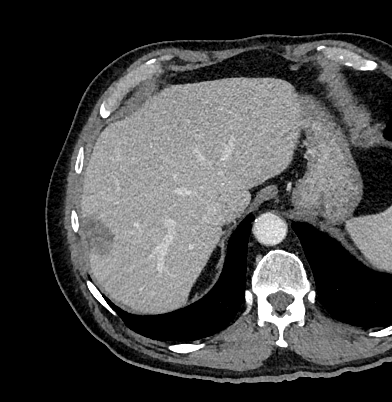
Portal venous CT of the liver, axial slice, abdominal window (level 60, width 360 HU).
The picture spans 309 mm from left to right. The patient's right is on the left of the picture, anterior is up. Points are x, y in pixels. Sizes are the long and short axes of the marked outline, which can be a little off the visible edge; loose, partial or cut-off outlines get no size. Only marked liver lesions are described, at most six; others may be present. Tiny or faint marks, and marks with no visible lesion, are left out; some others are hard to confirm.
Poorly enhancing, hypoattenuating lesion in the right lobe. It is larger on the slices below. Its attenuation is about 55 HU; the adjacent liver is about 105 HU. Position: (97, 238).